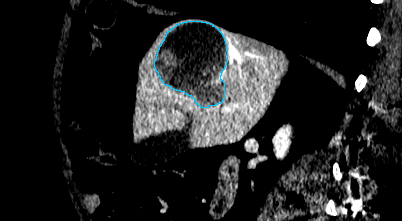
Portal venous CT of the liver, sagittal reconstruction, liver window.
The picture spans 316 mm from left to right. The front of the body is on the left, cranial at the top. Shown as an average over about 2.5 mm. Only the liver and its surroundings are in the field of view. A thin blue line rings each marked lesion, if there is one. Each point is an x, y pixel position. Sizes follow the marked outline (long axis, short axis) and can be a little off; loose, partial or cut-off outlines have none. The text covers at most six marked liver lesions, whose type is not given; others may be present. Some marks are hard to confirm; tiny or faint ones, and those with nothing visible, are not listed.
- Findings: There is a hypoattenuating lesion in the liver, measuring about 69 x 58 mm.
- Appearance: Its attenuation is about 50 HU; the adjacent liver is about 130 HU. It is partially enhancing. It is well defined.
- Impression: Hypoattenuating lesion, 6.9 cm, in the liver.